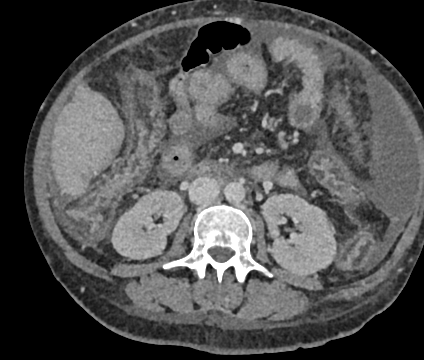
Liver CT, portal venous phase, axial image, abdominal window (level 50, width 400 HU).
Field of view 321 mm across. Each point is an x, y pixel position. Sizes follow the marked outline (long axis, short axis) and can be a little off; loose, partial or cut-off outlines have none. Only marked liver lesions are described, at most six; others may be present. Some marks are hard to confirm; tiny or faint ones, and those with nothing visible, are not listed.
This slice shows a hypoattenuating lesion in the right hepatic lobe. This slice passes near its lower end. It lies at (85, 177).